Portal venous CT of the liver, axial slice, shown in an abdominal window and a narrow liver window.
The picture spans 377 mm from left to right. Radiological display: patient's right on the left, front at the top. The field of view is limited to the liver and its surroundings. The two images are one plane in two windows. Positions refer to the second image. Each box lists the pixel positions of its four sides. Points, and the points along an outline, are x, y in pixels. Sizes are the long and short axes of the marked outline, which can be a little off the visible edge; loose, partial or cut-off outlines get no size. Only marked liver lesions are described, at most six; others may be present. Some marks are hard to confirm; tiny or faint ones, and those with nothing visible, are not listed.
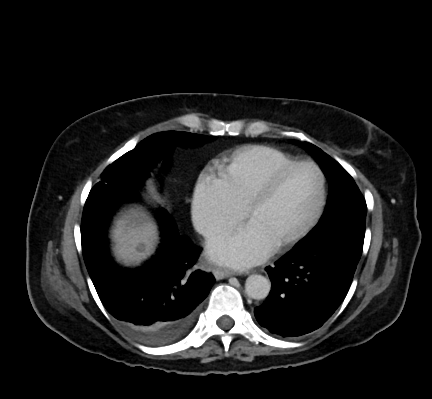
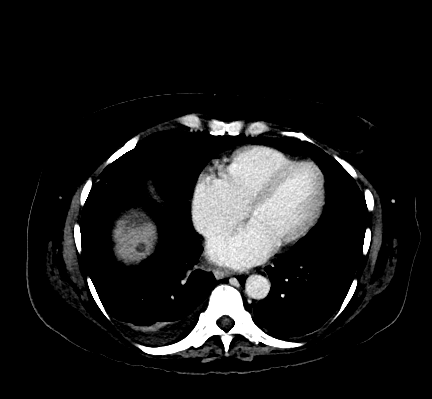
{"findings": "There is a hypoattenuating lesion in the right lobe, measuring about 9 mm. It is too small to characterize.", "position": "(139, 243) (144, 244) (145, 246) (144, 250) (138, 251) (136, 249) (136, 246).", "impression": "Hypoattenuating lesion in the right lobe, 9 mm on this slice."}